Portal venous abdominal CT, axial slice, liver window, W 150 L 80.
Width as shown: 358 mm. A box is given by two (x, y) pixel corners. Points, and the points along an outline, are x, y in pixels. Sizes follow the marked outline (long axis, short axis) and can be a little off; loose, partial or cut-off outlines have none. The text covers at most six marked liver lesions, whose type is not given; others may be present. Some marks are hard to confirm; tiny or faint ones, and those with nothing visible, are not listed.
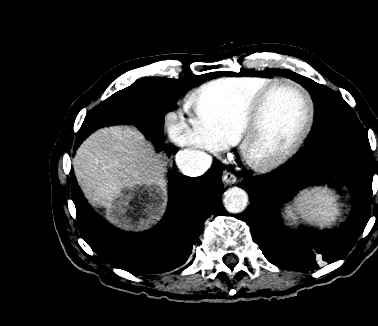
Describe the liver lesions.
There is a hypoattenuating, poorly enhancing lesion in the right lobe. It is larger on the slices below.
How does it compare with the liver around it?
Its attenuation is about 55 HU; the adjacent liver is about 100 HU.
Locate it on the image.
Location on the image: (134, 207).